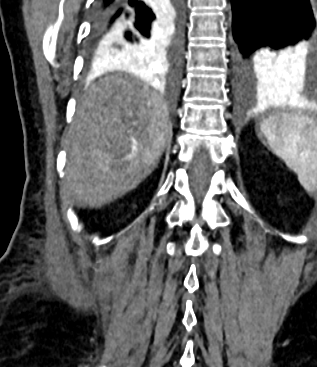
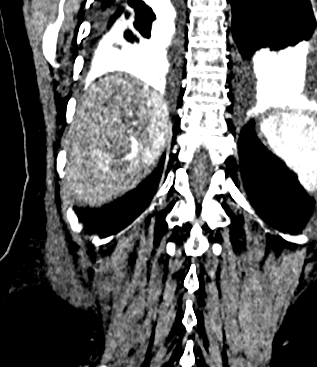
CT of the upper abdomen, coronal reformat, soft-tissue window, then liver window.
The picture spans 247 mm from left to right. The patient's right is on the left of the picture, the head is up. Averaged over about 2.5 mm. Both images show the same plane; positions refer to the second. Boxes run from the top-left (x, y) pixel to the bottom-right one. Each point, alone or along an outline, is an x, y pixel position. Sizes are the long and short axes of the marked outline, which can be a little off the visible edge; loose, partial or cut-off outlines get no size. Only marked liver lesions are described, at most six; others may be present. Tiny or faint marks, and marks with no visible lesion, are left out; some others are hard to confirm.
There is a large heterogeneous lesion in the right hepatic lobe. Only its margin lies in this plane. Its outline is notched, as when neighboring lesions touch. It lies at (116, 124).